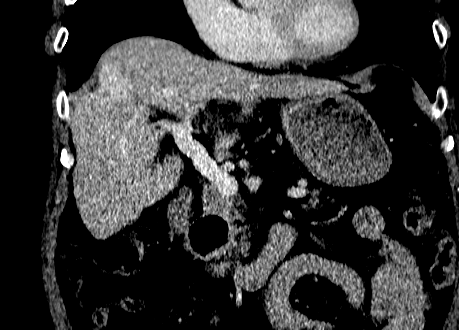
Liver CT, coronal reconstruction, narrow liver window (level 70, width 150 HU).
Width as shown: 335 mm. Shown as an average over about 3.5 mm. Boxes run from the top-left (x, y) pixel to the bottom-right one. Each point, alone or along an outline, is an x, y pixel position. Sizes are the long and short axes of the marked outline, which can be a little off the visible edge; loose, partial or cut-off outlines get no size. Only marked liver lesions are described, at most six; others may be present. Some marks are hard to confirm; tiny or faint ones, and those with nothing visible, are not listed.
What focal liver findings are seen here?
Hypoattenuating lesion in the right liver lobe, subcapsular.
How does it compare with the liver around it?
It is hypoattenuating to the liver parenchyma by about 50 HU (35 versus 85 HU).
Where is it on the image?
It lies at (92, 84).